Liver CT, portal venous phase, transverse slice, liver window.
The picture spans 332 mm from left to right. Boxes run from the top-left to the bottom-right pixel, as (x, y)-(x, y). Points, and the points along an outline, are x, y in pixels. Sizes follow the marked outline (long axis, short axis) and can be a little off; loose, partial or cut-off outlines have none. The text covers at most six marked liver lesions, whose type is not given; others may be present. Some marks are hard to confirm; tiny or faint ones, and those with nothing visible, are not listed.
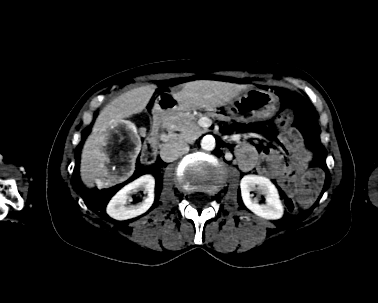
A hypoattenuating lesion is seen in the right lobe. Its attenuation is about 50 HU; the adjacent liver is about 115 HU. It enhances only in part, measuring from about 25 to 85 HU. Position: (119, 147).